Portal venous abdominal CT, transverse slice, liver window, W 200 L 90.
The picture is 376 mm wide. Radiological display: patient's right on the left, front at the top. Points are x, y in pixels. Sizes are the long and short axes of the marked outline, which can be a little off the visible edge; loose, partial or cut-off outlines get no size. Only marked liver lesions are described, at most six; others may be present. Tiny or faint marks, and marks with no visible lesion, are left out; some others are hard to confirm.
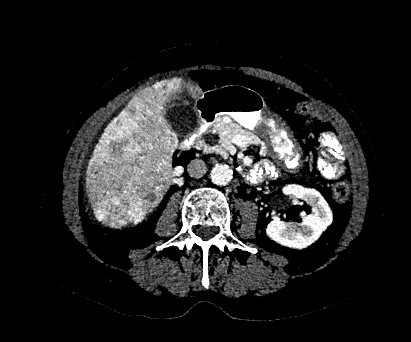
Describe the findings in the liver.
There are five marked areas on this slice; they are parts of two liver lesions. (1a) Hyperattenuating part in the right liver lobe, at (133, 214). This slice passes near its lower end. (1b) Hypoattenuating part, in the right hepatic lobe, at (149, 199). It is larger on the slices above. (2a) Hyperattenuating part in the right liver lobe, anteriorly, at (127, 126). It is larger on the slices above. (2b) Hypoattenuating part, in the liver, at (131, 111). This slice passes near its lower end. (2c) Hypoattenuating part in the right hepatic lobe, at (116, 146). It is larger on the slices above.
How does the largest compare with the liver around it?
Part 1a measures about 135 HU against about 115 HU in the liver around it.